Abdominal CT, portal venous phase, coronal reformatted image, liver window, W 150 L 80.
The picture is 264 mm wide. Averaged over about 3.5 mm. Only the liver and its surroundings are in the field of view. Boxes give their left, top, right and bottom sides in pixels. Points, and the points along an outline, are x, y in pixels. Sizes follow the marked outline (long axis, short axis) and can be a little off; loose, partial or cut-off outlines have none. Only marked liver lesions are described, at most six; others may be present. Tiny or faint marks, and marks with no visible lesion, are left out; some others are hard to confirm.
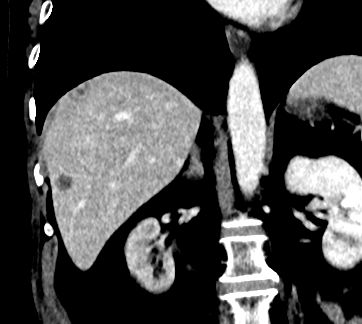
- Findings: This plane shows two marked liver lesions. (1) Round hypoattenuating lesion, 13 x 12 mm, in the right lobe, within left=55, top=174, right=72, bottom=191. (2) Hypoattenuating focal lesion, in the right hepatic lobe, at (79, 91).
- Appearance: Lesion 1's attenuation is about 65 HU; the adjacent liver is about 105 HU.
- Impression: Multiple liver lesions in the right lobe, up to 1.3 cm here.